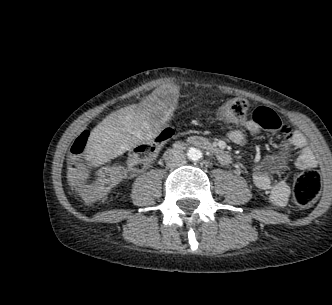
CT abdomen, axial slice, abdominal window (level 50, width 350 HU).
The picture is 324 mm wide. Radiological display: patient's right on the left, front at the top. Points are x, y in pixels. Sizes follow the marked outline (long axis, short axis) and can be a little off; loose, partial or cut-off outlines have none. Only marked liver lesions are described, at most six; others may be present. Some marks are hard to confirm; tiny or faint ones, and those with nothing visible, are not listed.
Findings: A hypoattenuating lesion is seen in the liver, abutting the liver capsule; it measures about 3.9 x 2.6 cm on this slice. It measures about 50 HU against about 90 HU in the liver around it.
Conclusion: Hypoattenuating lesion in the liver, 3.9 cm on this slice.